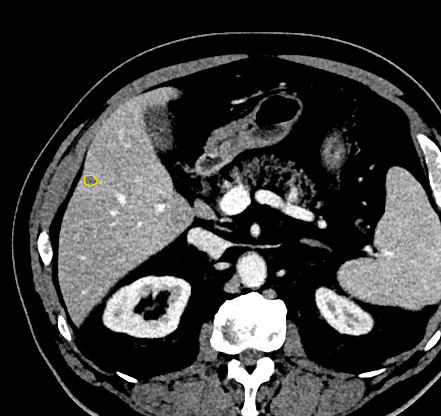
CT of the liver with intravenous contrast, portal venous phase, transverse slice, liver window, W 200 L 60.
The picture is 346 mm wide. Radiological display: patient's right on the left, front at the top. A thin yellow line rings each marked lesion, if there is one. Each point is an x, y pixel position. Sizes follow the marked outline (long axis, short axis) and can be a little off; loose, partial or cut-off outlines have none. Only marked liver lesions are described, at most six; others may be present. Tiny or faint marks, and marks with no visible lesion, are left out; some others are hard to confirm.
There is a hypoattenuating lesion in the right lobe, measuring about 0.9 x 0.7 cm. It is too small to characterize.